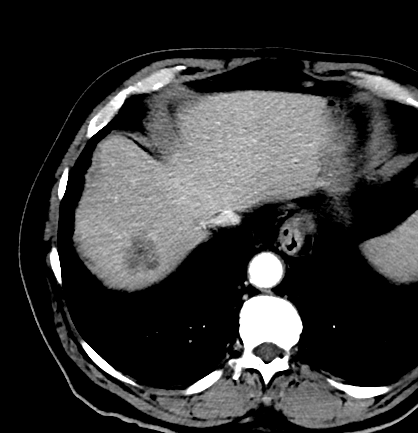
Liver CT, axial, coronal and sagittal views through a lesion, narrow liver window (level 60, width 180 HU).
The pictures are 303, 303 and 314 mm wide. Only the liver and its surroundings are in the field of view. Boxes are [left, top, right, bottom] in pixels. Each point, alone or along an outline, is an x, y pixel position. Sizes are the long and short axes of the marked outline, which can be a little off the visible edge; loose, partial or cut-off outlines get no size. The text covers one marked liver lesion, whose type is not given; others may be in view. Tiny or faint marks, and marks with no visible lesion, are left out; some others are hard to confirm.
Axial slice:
Rounded hypoattenuating lesion in the right liver lobe, about 29 by 27 mm. It measures about 50 HU against about 80 HU in the liver around it. Position: [124, 232, 159, 270].
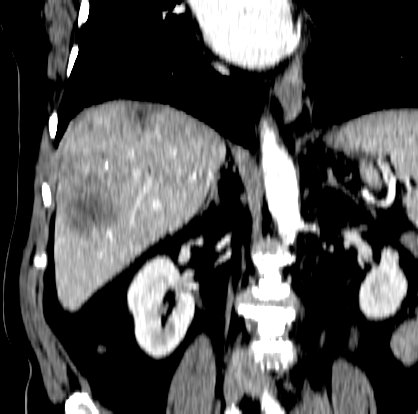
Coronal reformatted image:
26 by 20 mm. Its bounding box is [124, 104, 158, 130].
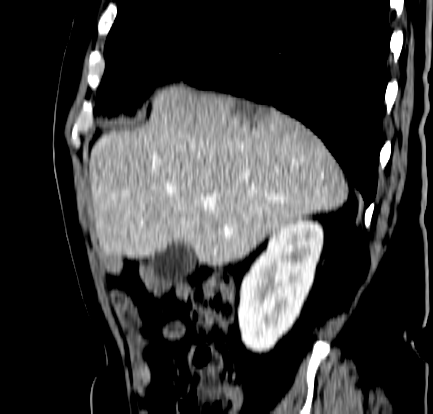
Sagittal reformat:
28 by 18 mm overall. It lies within [231, 100, 269, 130].
Conclusion: The lesion is 2.6 x 2.9 x 2.2 cm in extent (transverse x anteroposterior x craniocaudal), about 6.5 mL.